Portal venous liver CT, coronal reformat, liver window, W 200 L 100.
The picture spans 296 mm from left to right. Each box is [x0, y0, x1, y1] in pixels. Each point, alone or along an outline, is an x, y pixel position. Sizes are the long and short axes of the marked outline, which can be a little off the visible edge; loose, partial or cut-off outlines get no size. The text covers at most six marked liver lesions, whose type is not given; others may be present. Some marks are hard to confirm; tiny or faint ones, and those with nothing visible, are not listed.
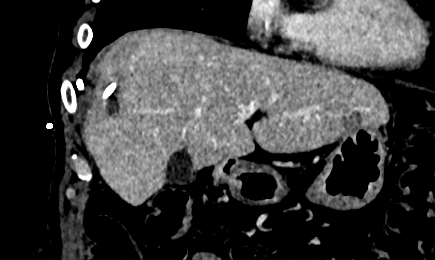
Two focal liver lesions are marked on this plane. (1) Hypoattenuating lesion, in the right hepatic lobe, at (110, 105). (2) 1.5 x 1.3 cm round hypoattenuating focal lesion in the left liver lobe, within [342, 112, 361, 131]. Lesion 1's attenuation is about 40 HU; the adjacent liver is about 105 HU. It is well circumscribed.